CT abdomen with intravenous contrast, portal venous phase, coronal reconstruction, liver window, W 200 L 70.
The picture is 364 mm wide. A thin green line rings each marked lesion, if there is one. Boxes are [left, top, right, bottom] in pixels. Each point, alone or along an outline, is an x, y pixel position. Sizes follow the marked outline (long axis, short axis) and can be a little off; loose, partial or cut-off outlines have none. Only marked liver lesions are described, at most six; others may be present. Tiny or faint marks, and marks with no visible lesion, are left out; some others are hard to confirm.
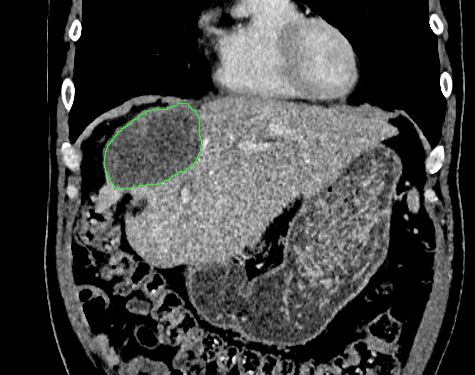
Findings: Ovoid poorly enhancing, hypoattenuating lesion in the liver, about 84 by 55 mm. It measures about 40 HU against about 85 HU in the liver around it.
Summary: Ovoid poorly enhancing, hypoattenuating lesion, 8.4 cm, in the liver.